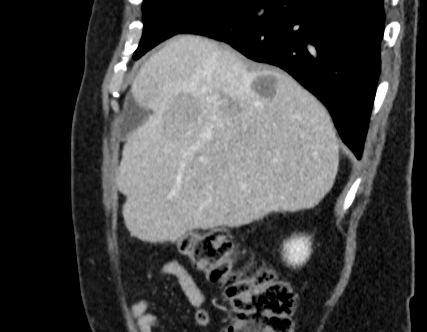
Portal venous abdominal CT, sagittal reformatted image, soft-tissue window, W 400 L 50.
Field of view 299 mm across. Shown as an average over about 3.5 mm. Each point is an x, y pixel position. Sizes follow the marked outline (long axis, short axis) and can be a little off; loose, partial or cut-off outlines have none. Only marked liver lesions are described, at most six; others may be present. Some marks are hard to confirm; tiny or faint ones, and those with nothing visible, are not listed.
On this image: This plane shows three marked liver lesions. (1) 32 x 22 mm hypoattenuating lesion in the right lobe, at (183, 111). (2) Rounded hypoattenuating, poorly enhancing lesion, 19 x 18 mm, in the right liver lobe, at (265, 85). (3) 16 x 14 mm rounded hypoattenuating lesion in the right hepatic lobe, at (229, 108). Lesion 1's attenuation is about 105 HU; the adjacent liver is about 130 HU.
IMPRESSION: Multiple liver lesions in the right lobe, up to 3.2 cm here. All are hypoattenuating to the liver.